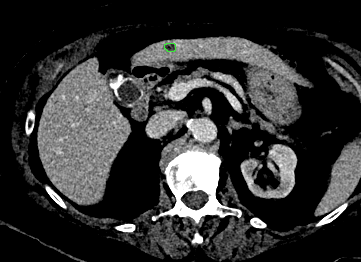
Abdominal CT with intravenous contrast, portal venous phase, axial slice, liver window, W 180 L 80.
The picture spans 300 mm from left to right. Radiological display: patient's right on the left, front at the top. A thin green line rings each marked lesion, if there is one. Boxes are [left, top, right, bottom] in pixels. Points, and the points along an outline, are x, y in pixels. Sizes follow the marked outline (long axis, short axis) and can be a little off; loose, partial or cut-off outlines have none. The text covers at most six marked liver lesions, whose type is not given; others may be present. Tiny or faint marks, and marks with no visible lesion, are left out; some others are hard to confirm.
- Findings: This slice shows a hypoattenuating lesion in the left hepatic lobe, about 9 x 6 mm. At this size it is too small to characterize.
- Impression: Hypoattenuating lesion in the left hepatic lobe, 9 mm on this slice.